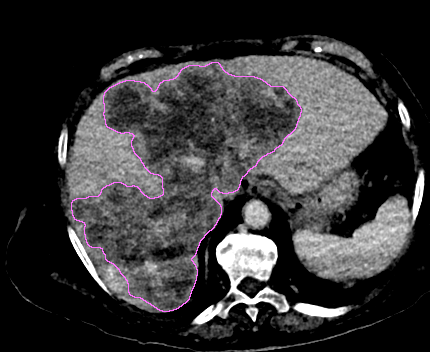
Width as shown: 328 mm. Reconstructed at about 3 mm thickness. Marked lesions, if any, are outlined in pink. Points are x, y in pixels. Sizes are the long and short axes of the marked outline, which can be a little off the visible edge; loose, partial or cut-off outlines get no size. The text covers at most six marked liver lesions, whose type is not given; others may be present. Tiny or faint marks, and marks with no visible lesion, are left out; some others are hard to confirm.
Liver CT, portal venous phase, transverse slice, narrow liver window (level 100, width 180 HU).
FINDINGS: Hypoattenuating mass in the liver, about 196 x 124 mm overall. Its attenuation is about 65 HU; the adjacent liver is about 110 HU. It is partially enhancing, ranging from about 30 to 95 HU. It could be a cluster of lesions or two adjacent lesions that have merged.
IMPRESSION: Hypoattenuating mass, 19.6 cm, in the liver.